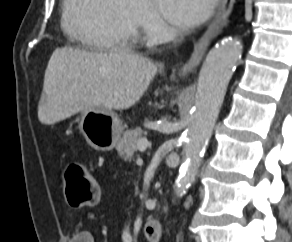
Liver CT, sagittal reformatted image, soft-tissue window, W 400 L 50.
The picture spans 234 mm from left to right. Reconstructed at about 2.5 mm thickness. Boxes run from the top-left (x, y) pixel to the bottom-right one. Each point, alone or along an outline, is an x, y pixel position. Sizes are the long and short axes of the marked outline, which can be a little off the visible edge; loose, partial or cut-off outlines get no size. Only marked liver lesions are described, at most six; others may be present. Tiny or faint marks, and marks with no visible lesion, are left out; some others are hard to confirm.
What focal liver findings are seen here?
There is a hypoattenuating focal lesion in the left liver lobe, measuring about 12 x 6 mm.
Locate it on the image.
Position: (40, 92) to (47, 105).